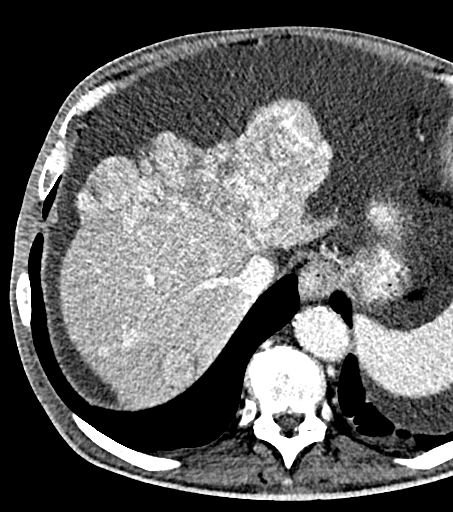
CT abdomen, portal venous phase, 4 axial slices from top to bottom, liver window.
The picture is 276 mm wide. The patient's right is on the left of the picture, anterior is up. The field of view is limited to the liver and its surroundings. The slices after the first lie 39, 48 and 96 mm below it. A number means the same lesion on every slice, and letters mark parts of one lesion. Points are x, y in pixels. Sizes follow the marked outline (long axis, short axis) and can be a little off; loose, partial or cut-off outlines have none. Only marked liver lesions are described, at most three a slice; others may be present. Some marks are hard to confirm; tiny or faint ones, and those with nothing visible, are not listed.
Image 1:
This slice shows three marked liver lesions. (1) Large lesion with heterogeneous contrast enhancement, in the liver, at (282, 153). (2) Almost isoattenuating lesion, 25 x 22 mm, in the right hepatic lobe, toward the back, abutting the liver capsule, at (179, 366). (3) Hyperattenuating lesion, 11 x 10 mm, in the right hepatic lobe, at (130, 339). Lesion 1 ranges from about 55 to 115 HU. It may consist of adjoining lesions.
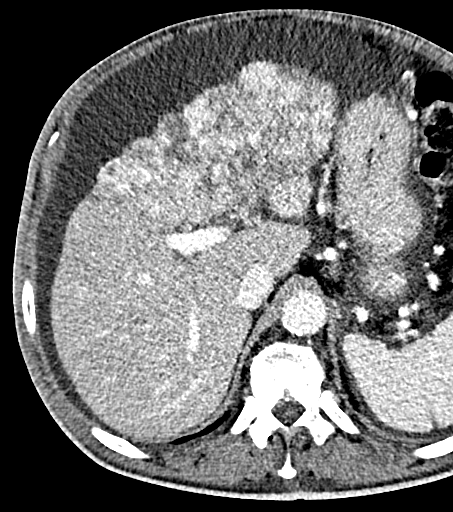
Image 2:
(1) Large heterogeneously enhancing lesion in the liver. Its values run from about 45 to 110 HU. Location on the image: (264, 138).
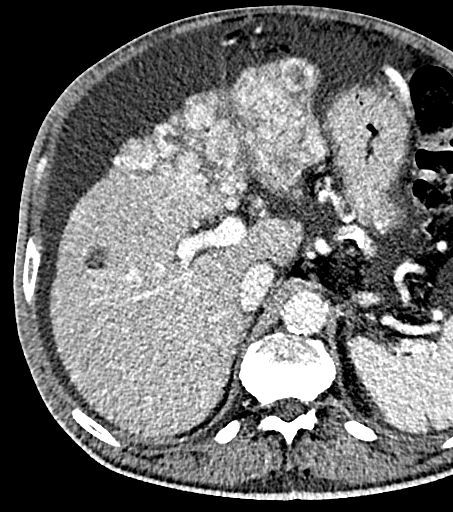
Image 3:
Two marked liver lesions are seen on this slice. (1) Large heterogeneously enhancing lesion, mostly in the left hepatic lobe, at (268, 110). (4) Round poorly enhancing, hypoattenuating lesion, 16 x 14 mm, in the right lobe, at (97, 258). Lesion 1's values run from about 45 to 110 HU. It could be a cluster of lesions or two adjacent lesions that have merged.
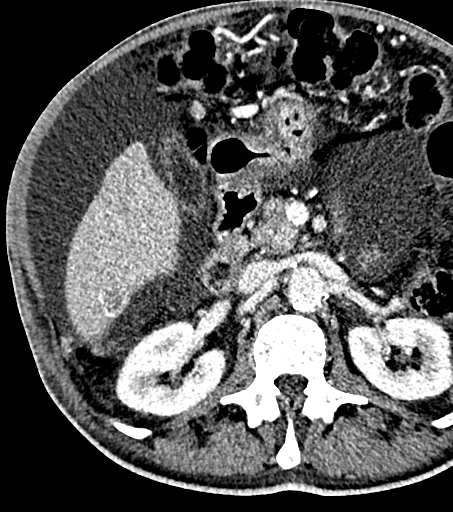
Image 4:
(5) Faintly hypoattenuating focal lesion in the right liver lobe. It measures about 60 HU against about 75 HU in the liver around it. Position: (113, 300).
Summary: Five marked liver lesions are seen on these slices in both lobes.